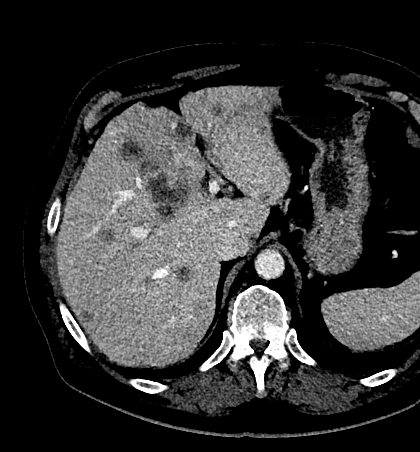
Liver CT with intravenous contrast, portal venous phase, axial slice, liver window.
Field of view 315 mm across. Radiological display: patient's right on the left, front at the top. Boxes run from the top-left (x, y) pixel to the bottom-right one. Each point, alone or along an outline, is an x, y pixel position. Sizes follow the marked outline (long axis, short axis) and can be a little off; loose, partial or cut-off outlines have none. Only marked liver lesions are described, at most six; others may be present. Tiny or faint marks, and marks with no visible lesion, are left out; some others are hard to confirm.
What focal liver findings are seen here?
This slice shows at least six marked liver lesions. (1) Large hypoattenuating mass in the liver, at (171, 188). (2) 1.3 x 1.0 cm oval hypoattenuating focal lesion in the right liver lobe, outline 103,229 111,230 113,232 114,238 111,241 107,242 99,237 98,233 100,230. (3) Round hypoattenuating lesion, 1.1 x 1.1 cm, in the right lobe, outline 181,267 188,268 190,272 189,277 186,280 181,280 177,277 176,272. (4) Hypoattenuating focal lesion, 0.9 cm, in the right hepatic lobe, toward the back, outline 84,311 91,313 92,319 89,321 83,320 81,314. (5) Hypoattenuating lesion, 0.8 cm, in the left liver lobe, outline 217,105 221,108 221,112 219,114 215,114 212,111 213,107. (6) 0.7 cm hypoattenuating lesion in the left hepatic lobe, outline 264,193 267,193 269,195 269,198 265,201 263,201 260,197. Lesion 4 is too small to characterize.
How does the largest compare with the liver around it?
Lesion 1 is hypoattenuating to the liver parenchyma by about 30 HU (80 versus 110 HU). It enhances unevenly, from about 40 to 110 HU. Its outline is notched, as when neighboring lesions touch.